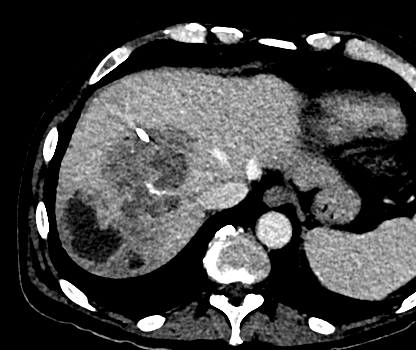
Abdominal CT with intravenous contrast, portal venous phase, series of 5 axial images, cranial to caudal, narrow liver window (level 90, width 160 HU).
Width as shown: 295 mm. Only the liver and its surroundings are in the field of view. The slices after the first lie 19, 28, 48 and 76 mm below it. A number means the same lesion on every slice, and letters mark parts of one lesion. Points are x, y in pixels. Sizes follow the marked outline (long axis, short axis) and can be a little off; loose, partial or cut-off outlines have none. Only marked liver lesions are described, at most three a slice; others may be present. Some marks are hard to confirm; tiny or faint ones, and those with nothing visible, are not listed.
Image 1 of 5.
(1) Lobulated hypoattenuating mass mainly in the right lobe, about 118 x 72 mm overall. Its attenuation is about 65 HU; the adjacent liver is about 100 HU. It enhances only in part, measuring from about 20 to 95 HU.
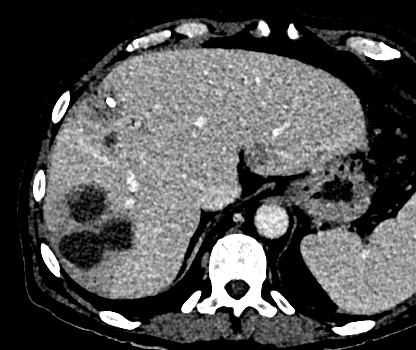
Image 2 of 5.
This slice shows five marked liver lesions. (1) Lobulated hypoattenuating mass in the right lobe, 61 x 53 mm overall, at (95, 234). (2) Hypoattenuating lesion, in the right lobe, toward the front, at (97, 110). (3) Hypoattenuating lesion, 17 x 14 mm, in the liver, at (257, 156). Lesion 1 is hypoattenuating to the liver parenchyma by about 70 HU (30 versus 100 HU). It enhances only in part, measuring from about 10 to 75 HU.
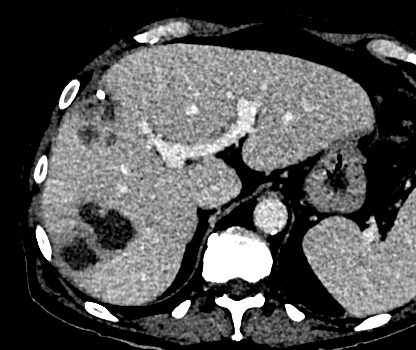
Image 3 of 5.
Four marked liver lesions are seen on this slice. (1) Lobulated hypoattenuating lesion, in the right hepatic lobe, posteriorly, at (108, 232). This slice passes near its lower end. (2) Hypoattenuating focal lesion, in the right hepatic lobe, toward the front, at (105, 109). (4) Round poorly enhancing, hypoattenuating focal lesion, 16 x 15 mm, in the right lobe, at (88, 134). Lesion 1 measures about 30 HU against about 105 HU in the liver around it. It is partially enhancing, ranging from about 10 to 80 HU.
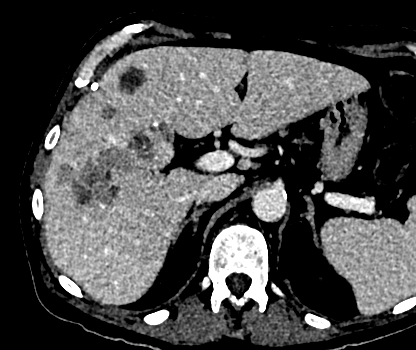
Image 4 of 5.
Three marked liver lesions are seen on this slice. (5) Large hypoattenuating mass mainly in the right lobe, at (94, 180). (6) Hypoattenuating, poorly enhancing focal lesion, 20 x 16 mm, in the liver, at (131, 79). (2) Hypoattenuating lesion, in the right liver lobe, anteriorly, at (108, 112). This slice passes near its lower end. Lesion 5's attenuation is about 80 HU; the adjacent liver is about 105 HU. It shows heterogeneous contrast enhancement, from about 45 to 105 HU.
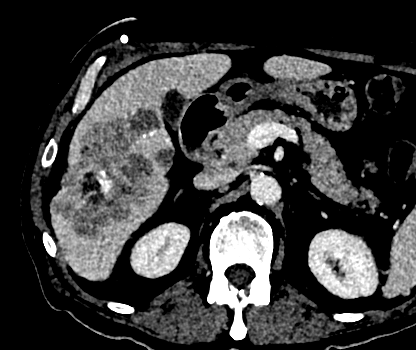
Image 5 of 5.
(5) Lobulated hypoattenuating lesion mostly in the right hepatic lobe, about 104 x 60 mm overall. Its attenuation is about 75 HU; the adjacent liver is about 110 HU. It shows heterogeneous contrast enhancement, from about 40 to 105 HU.
Summary: Eight marked liver lesions are seen on these slices in both lobes.